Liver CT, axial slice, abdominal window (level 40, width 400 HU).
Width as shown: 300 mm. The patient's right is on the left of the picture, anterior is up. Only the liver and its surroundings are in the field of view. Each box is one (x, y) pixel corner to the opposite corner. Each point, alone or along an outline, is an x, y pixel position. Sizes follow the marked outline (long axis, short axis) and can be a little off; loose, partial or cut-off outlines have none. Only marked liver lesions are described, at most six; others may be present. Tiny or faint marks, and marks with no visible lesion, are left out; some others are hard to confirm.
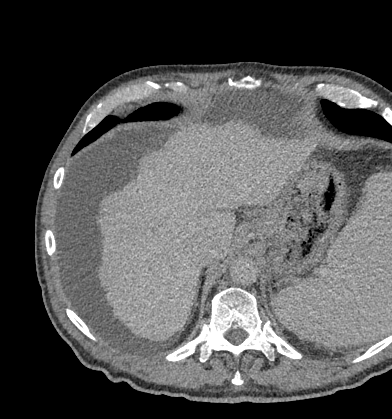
{"findings": "No liver lesion is outlined on this slice."}